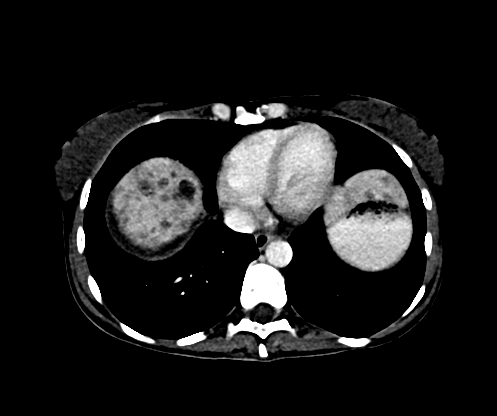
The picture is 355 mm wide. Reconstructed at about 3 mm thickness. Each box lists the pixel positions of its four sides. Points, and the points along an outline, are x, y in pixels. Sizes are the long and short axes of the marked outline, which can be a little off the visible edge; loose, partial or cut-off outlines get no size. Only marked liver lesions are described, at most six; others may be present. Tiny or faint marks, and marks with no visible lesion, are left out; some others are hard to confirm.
CT of the upper abdomen, portal venous phase, axial image, liver window.
Description: This slice shows at least three marked liver lesions. (1) Hypoattenuating lesion in the liver, at (185, 190). (2) Hypoattenuating focal lesion in the right lobe, at (149, 188). It is larger on the slices below. (3) Hypoattenuating lesion, 7 mm, in the right lobe, within left=161, top=220, right=169, bottom=227. At this size, lesion 3 is too small to characterize. Lesion 1 measures about 25 HU against about 95 HU in the liver around it.
Impression: Multiple liver lesions. All are hypoattenuating to the liver.